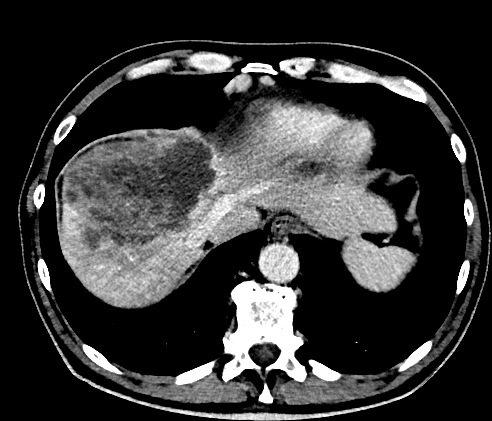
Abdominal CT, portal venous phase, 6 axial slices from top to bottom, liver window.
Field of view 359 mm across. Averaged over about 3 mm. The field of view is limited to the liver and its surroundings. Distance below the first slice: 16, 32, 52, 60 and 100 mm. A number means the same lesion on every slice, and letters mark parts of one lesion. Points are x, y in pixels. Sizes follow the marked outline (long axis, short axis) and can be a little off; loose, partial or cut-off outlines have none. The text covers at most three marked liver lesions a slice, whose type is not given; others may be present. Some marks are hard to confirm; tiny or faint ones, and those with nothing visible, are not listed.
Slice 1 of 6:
(1) There is a poorly enhancing, hypoattenuating lesion mostly in the right hepatic lobe, measuring about 115 by 82 mm. It is hypoattenuating to the liver parenchyma by about 45 HU (45 versus 90 HU).
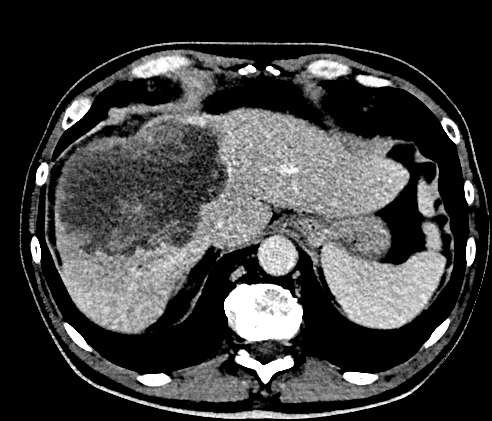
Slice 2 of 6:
(1) There is a hypoattenuating, poorly enhancing mass lesion mainly in the right lobe, measuring about 132 by 91 mm. It is hypoattenuating to the liver parenchyma by about 50 HU (35 versus 85 HU).
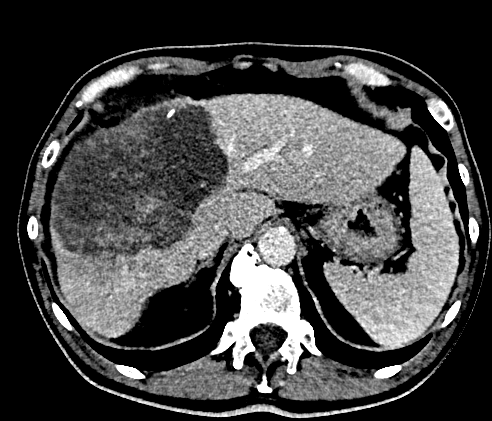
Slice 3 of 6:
(1) There is a hypoattenuating, poorly enhancing mass mostly in the right hepatic lobe, measuring about 144 by 101 mm. Its attenuation is about 35 HU; the adjacent liver is about 85 HU.
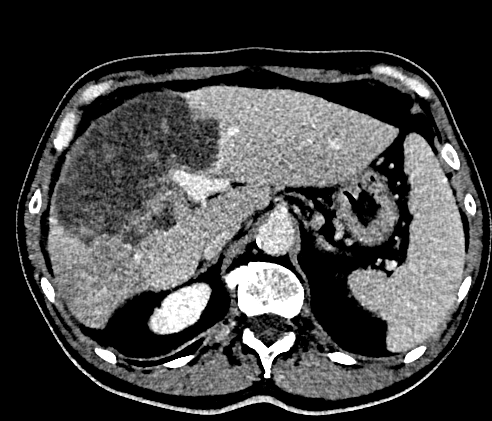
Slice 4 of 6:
(1) A hypoattenuating, poorly enhancing lesion is seen mostly in the right hepatic lobe; it measures about 137 by 95 mm on this slice. Its attenuation is about 35 HU; the adjacent liver is about 90 HU.
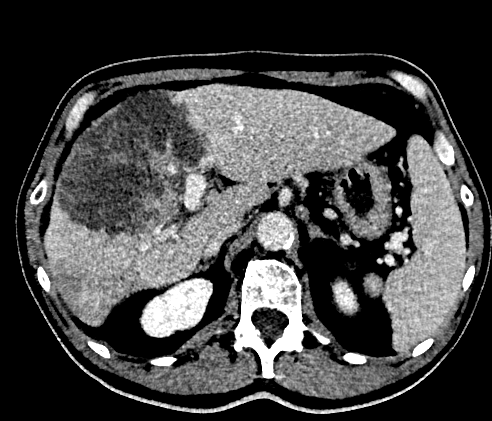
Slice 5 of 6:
(1) This slice shows a poorly enhancing, hypoattenuating lesion mainly in the right lobe, subcapsular, about 117 by 86 mm. It is hypoattenuating to the liver parenchyma by about 55 HU (35 versus 90 HU).
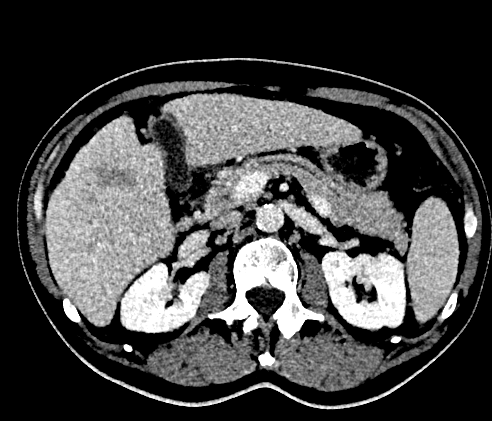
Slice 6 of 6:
(1) This slice shows a hypoattenuating lesion in the right lobe. It is larger on the slices above. Its attenuation is about 70 HU; the adjacent liver is about 95 HU. Position: (121, 178).
Impression: The scan holds one marked liver lesion in the right lobe. It is 12.9 x 13.1 x 13.6 cm in extent (transverse x anteroposterior x craniocaudal), about 820 mL.